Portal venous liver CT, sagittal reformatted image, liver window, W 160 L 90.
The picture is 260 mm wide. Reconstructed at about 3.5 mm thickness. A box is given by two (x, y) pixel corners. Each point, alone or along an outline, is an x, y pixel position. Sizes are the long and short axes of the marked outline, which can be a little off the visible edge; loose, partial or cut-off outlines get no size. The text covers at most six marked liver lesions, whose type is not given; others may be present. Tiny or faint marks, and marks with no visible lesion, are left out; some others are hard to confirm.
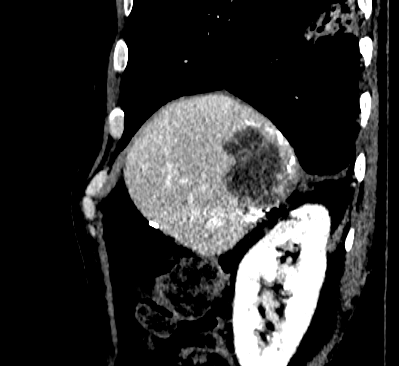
There is a hypoattenuating lesion in the right hepatic lobe, toward the back, measuring about 54 by 43 mm. It is hypoattenuating to the liver parenchyma by about 65 HU (50 versus 115 HU). It is partially enhancing, ranging from about 30 to 90 HU. Its edge follows (245, 127) (256, 127) (274, 136) (287, 159) (284, 186) (278, 200) (270, 206) (258, 206) (248, 201) (241, 201) (232, 195) (227, 188) (224, 176) (230, 158) (223, 146) (234, 133).